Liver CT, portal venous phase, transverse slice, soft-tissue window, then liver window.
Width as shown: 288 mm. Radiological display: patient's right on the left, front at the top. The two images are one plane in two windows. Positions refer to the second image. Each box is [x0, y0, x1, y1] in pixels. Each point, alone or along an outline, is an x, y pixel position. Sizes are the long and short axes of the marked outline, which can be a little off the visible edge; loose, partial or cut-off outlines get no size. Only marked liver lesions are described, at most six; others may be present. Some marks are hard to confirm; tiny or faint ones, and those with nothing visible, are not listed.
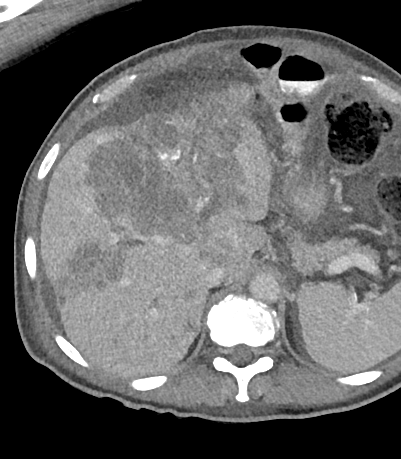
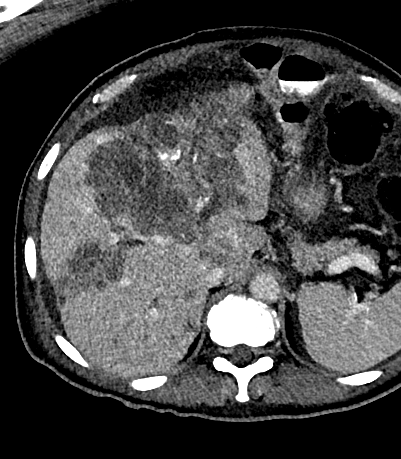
- Findings: Four focal liver lesions are marked on this slice. (1) Lobulated hypoattenuating lesion, 13.2 x 12.3 cm overall, in the liver, within [84, 92, 247, 267]. (2) Hypoattenuating lesion, 5.7 x 3.7 cm, in the right liver lobe, outline 90,239 100,241 121,250 124,255 122,274 117,280 110,281 101,289 83,290 71,293 68,294 61,302 59,299 60,292 57,288 56,282 64,273 66,261 75,248 80,243. (3) 0.9 cm hypoattenuating lesion in the liver, outline 189,322 196,325 195,331 190,332 186,330 185,327. (4) Hypoattenuating lesion, in the liver, at (190, 294). It is larger on the slices above.
- Appearance: Lesion 1 is hypoattenuating to the liver parenchyma by about 35 HU (65 versus 100 HU). It is partially enhancing, ranging from about 35 to 100 HU. Its outline is notched, as when neighboring lesions touch.
- Impression: Four liver lesions in both lobes, the largest 13.2 cm on this slice. All are hypoattenuating to the liver.